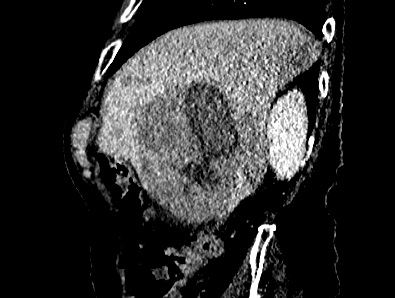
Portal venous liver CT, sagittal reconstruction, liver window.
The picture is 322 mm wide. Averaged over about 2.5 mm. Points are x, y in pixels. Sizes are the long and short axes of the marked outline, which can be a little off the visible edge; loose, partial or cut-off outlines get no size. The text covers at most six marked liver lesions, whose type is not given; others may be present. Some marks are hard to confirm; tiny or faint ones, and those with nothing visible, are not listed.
A large hypoattenuating mass lesion is seen in the right liver lobe. It measures about 75 HU against about 110 HU in the liver around it. It is partially enhancing, ranging from about 35 to 105 HU. It lies at (195, 158).